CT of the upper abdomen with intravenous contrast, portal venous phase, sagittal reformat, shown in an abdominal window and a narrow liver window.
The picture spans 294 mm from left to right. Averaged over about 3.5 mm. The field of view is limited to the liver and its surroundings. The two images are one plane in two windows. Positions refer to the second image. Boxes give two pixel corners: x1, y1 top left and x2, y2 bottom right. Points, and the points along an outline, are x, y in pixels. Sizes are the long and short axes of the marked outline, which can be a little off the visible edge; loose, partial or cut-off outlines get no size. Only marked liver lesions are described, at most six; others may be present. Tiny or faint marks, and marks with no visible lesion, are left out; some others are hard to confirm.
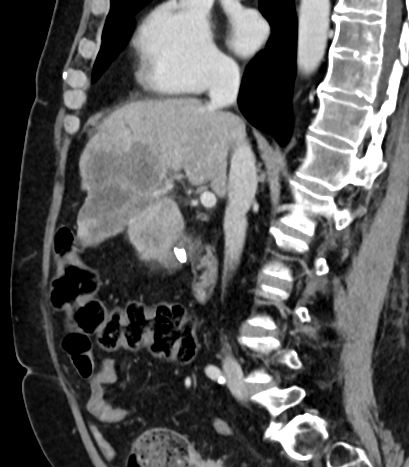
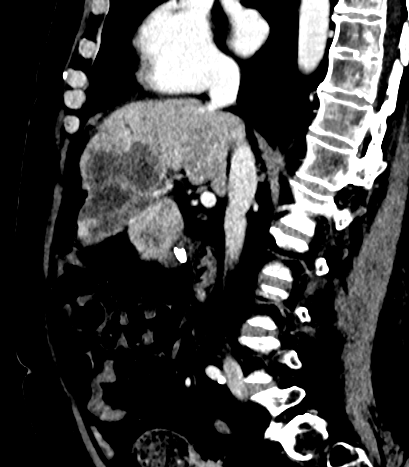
{"findings": "One marked liver lesion appears as at least two separate parts on this plane. (1a) Large hypoattenuating part, in the left liver lobe, subcapsular, at (119, 175). (1b) Hypoattenuating part, in the left liver lobe, at (154, 236).", "appearance": "Part 1a is hypoattenuating to the liver parenchyma by about 45 HU (55 versus 100 HU). It enhances only in part, measuring from about 35 to 90 HU."}